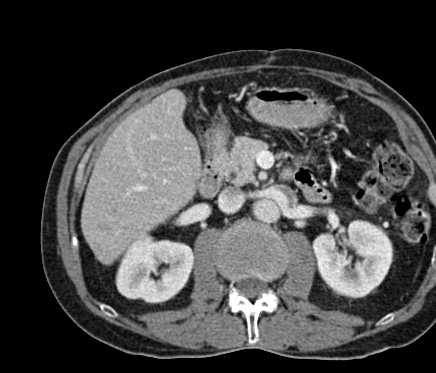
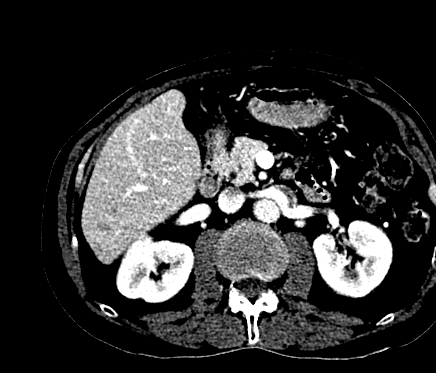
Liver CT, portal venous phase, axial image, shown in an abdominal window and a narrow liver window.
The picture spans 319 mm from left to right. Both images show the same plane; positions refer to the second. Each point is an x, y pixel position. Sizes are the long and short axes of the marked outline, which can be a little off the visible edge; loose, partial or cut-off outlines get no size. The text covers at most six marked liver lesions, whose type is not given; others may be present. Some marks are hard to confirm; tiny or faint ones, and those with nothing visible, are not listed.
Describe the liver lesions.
A hypoattenuating lesion is seen in the right lobe. It is larger on the slices below.
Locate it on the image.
Position: (106, 228).